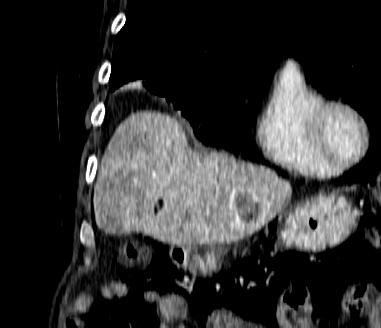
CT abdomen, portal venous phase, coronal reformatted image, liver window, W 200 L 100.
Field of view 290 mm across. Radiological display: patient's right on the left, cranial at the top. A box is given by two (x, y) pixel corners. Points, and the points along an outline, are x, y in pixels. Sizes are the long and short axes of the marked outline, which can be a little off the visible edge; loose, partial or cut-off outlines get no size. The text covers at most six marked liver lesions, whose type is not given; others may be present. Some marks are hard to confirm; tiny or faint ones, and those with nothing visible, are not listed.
{"findings": "Two marked liver lesions are seen on this plane. (1) Large mildly hypoattenuating lesion, mainly in the right lobe, at (137, 139). (2) 26 x 18 mm oval hypoattenuating lesion in the left hepatic lobe, outline (237, 192) (248, 192) (249, 194) (252, 194) (253, 199) (258, 202) (261, 207) (261, 212) (259, 213) (256, 220) (252, 220) (251, 222) (241, 220) (238, 210) (236, 209) (234, 204).", "appearance": "Lesion 1 is hypoattenuating to the liver parenchyma by about 10 HU (110 versus 120 HU). It may consist of adjoining lesions.", "impression": "Two liver lesions in both lobes on this plane."}